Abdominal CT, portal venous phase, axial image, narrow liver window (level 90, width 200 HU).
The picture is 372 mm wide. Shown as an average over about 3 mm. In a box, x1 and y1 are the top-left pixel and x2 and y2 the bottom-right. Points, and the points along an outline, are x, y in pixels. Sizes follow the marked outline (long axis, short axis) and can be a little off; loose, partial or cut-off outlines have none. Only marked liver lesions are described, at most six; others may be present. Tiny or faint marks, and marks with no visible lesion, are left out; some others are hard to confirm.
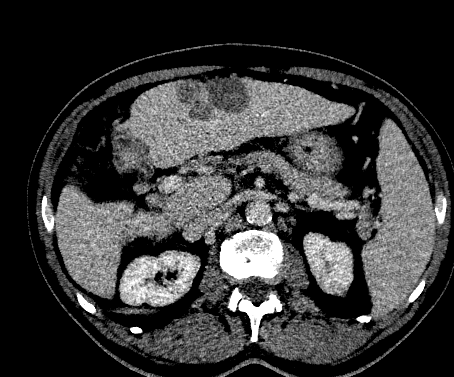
- Findings: One marked liver lesion appears as two separate parts on this slice. (1a) Large lobulated poorly enhancing, hypoattenuating part mainly in the left lobe, subcapsular, at (228, 93). It is larger on the slices above. (1b) Hypoattenuating part in the right lobe, at (135, 147). This slice passes near its lower end.
- Appearance: Part 1a is hypoattenuating to the liver parenchyma by about 50 HU (55 versus 105 HU). It could be a cluster of lesions or two adjacent lesions that have merged.